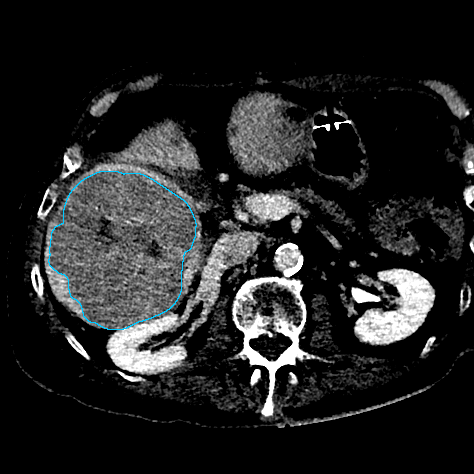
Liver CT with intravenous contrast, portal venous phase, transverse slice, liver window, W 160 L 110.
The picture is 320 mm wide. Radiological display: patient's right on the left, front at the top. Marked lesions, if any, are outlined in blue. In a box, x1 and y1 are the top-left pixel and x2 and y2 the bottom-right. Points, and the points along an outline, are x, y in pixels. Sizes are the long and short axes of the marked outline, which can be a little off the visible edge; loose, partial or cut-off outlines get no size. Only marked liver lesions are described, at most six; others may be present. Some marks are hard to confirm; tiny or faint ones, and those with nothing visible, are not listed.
Hypoattenuating lesion mostly in the right hepatic lobe, about 107 by 99 mm. Its attenuation is about 90 HU; the adjacent liver is about 115 HU.